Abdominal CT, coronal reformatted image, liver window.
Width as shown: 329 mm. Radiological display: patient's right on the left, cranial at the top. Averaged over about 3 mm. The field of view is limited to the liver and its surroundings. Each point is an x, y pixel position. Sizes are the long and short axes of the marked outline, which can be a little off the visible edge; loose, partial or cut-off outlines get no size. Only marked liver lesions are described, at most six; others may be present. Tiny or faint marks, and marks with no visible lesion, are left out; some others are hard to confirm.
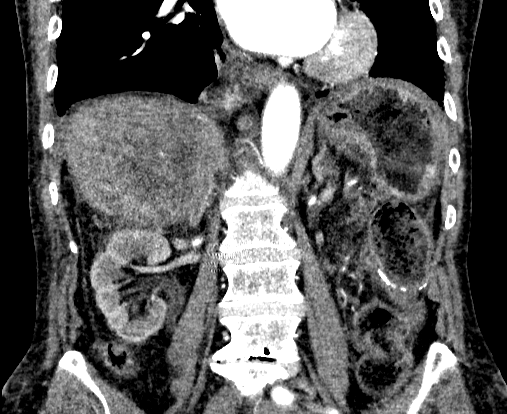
This plane shows a large mass mainly in the right lobe. It lies at (163, 167).